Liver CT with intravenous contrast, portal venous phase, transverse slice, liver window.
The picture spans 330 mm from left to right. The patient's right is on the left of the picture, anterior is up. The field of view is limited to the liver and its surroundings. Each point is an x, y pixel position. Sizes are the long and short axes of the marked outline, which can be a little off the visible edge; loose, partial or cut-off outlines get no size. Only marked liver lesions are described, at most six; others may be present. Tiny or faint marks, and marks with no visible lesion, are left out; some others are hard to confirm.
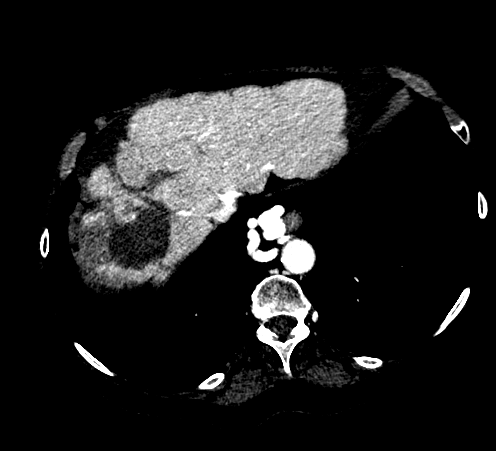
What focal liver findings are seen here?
There is a large hypoattenuating mass lesion in the right liver lobe.
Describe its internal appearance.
Its attenuation is about 55 HU; the adjacent liver is about 140 HU. It enhances only in part, measuring from about 35 to 100 HU.
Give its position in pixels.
Position: (133, 244).